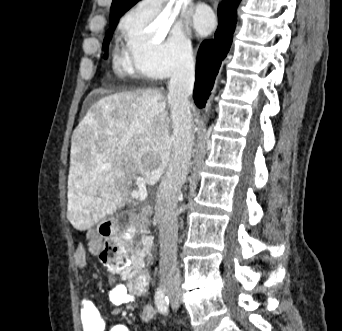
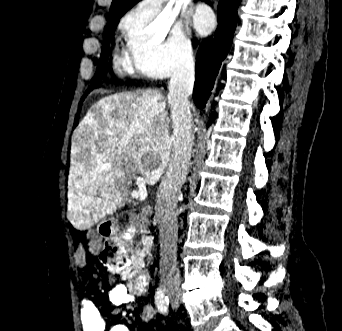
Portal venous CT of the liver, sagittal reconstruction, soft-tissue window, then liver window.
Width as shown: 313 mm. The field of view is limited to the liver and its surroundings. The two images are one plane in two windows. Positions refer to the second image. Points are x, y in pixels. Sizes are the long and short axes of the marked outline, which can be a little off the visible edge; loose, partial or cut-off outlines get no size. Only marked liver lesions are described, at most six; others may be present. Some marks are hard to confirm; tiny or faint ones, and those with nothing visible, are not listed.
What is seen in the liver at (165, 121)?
Mildly hypoattenuating lesion in the liver. Its attenuation is about 110 HU; the adjacent liver is about 125 HU.
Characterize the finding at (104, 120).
Large slightly hypoattenuating mass in the left liver lobe. It measures about 125 HU against about 135 HU in the liver around it.
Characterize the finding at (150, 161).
Rounded hypoattenuating lesion in the liver, about 2.1 x 2.0 cm. It measures about 100 HU against about 125 HU in the liver around it.